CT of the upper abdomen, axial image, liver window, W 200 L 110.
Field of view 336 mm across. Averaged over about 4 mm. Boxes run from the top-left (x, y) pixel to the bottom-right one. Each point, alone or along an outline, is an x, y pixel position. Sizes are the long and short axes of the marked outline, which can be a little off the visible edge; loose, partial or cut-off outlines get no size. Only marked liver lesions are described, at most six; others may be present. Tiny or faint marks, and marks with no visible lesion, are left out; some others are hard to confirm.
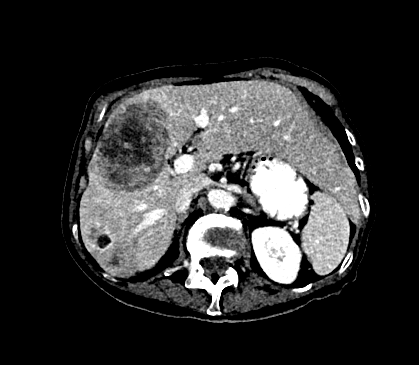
There are three marked areas on this slice; they are parts of two liver lesions. (1) 79 by 56 mm ovoid hypoattenuating mass lesion mainly in the right lobe, outline 147,101 153,101 157,103 166,113 164,127 168,135 168,145 164,153 163,167 152,183 146,187 130,191 109,188 106,186 102,176 96,168 100,139 110,120 120,113 126,106 134,103 144,103. (2a) Hypoattenuating part, in the right lobe, toward the back, at (119, 258). This slice passes near its lower end. (2b) Hypoattenuating part, in the right liver lobe, toward the back, at (98, 236). This slice passes near its lower end. Lesion 1 is hypoattenuating to the liver parenchyma by about 65 HU (75 versus 140 HU). It is heterogeneous, ranging from about 30 to 110 HU. It is well circumscribed.